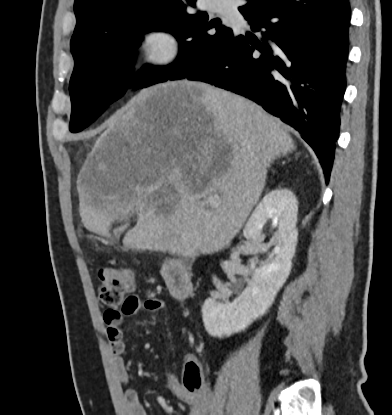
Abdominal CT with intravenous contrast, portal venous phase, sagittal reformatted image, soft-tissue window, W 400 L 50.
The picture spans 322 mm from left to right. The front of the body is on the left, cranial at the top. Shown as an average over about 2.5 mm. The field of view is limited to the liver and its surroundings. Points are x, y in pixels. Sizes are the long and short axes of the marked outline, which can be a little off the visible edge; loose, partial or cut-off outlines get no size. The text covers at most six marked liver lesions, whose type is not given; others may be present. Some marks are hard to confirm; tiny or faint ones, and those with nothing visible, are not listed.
There is a large poorly enhancing, hypoattenuating lesion in the liver. It measures about 35 HU against about 80 HU in the liver around it. It lies at (172, 129).